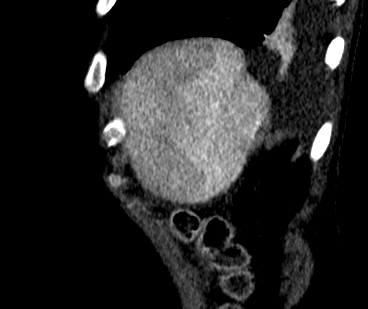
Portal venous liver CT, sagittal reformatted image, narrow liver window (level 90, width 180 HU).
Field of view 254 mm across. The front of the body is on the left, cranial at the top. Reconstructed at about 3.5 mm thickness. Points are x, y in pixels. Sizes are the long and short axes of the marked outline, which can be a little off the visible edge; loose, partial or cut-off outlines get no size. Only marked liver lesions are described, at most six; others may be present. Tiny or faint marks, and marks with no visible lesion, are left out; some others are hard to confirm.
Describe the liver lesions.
Slightly hypoattenuating lesion in the right liver lobe.
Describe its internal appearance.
It measures about 90 HU against about 105 HU in the liver around it.
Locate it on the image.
It lies at (162, 167).